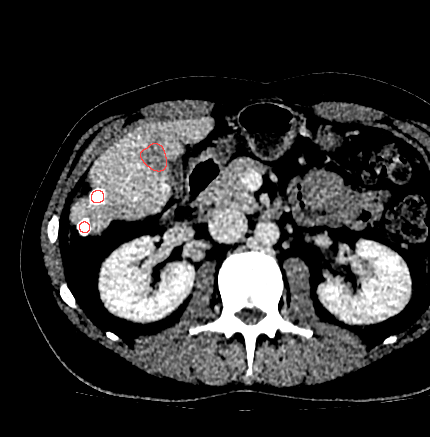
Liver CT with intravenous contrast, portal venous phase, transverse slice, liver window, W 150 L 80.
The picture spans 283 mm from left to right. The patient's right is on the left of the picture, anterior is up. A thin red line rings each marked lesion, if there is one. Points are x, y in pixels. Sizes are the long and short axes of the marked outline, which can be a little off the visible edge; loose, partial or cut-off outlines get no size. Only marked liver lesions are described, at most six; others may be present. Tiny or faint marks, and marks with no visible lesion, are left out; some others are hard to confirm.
- Findings: Three focal liver lesions are marked on this slice. (1) 18 x 15 mm rounded hypoattenuating focal lesion in the liver, at (154, 156). (2) 8 mm markedly hyperattenuating lesion in the right liver lobe, at (97, 196). (3) Markedly hyperattenuating focal lesion, 6 mm, in the right liver lobe, at (84, 227). Lesions 2 and 3 are too small to characterize.
- Appearance: Lesion 1 measures about 75 HU against about 100 HU in the liver around it.
- Impression: Multiple liver lesions, up to 1.8 cm here.